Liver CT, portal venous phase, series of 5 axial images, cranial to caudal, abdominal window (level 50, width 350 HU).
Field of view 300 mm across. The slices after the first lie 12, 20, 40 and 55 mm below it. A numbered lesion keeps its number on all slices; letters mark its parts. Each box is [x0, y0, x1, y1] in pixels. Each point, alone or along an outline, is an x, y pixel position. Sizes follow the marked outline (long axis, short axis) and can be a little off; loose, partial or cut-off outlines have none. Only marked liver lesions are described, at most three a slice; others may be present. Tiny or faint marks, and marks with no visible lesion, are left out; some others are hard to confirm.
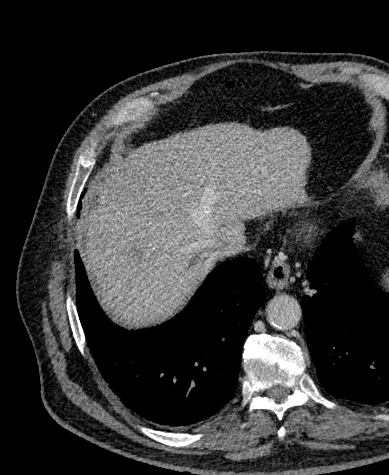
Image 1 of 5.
(1) A hypoattenuating focal lesion is seen in the right hepatic lobe. It is larger on the slices below. It lies at (135, 253).
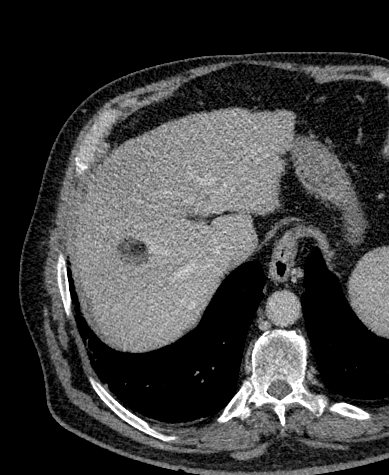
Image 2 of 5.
(1) This slice shows a rounded hypoattenuating lesion in the right lobe, about 2.5 x 2.2 cm. Its attenuation is about 10 HU; the adjacent liver is about 75 HU. It is heterogeneous, ranging from about -50 to 45 HU. It lies within [117, 238, 147, 267].
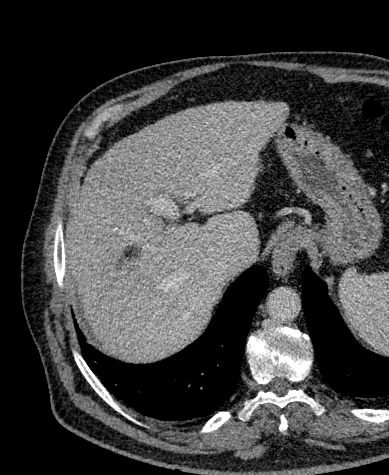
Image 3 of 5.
(1) This slice shows a hypoattenuating lesion in the right liver lobe. It is larger on the slices above. It is hypoattenuating to the liver parenchyma by about 85 HU (-10 versus 75 HU). It lies at (133, 252).
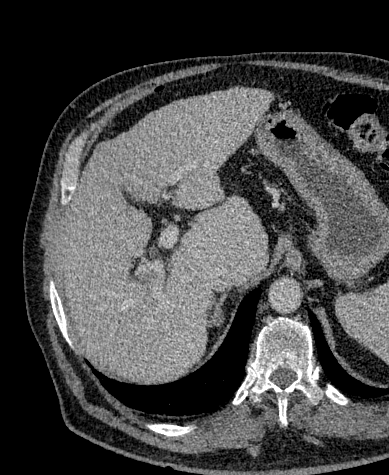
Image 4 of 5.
No marked lesion here. The liver measures about 80 HU.
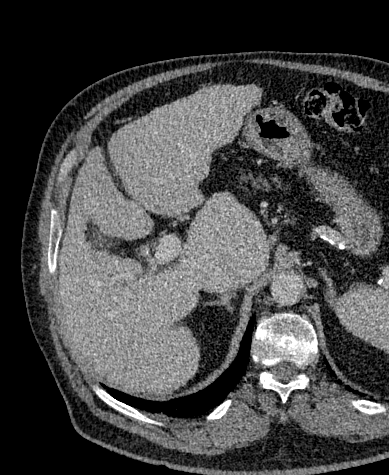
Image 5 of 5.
No marked lesion here. Liver attenuation is about 80 HU.
Conclusion: These slices show one marked liver lesion in the right lobe.